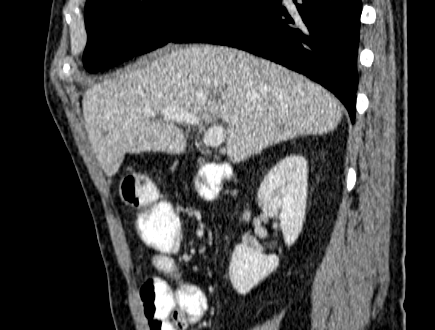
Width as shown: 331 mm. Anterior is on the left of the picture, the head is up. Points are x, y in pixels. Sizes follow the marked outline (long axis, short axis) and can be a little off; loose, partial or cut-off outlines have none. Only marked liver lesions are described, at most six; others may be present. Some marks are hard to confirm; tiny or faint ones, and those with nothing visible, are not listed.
CT of the upper abdomen with intravenous contrast, portal venous phase, sagittal reformat, soft-tissue window, W 350 L 50.
Three focal liver lesions are marked on this plane. (1) 1.8 x 1.3 cm hypoattenuating, poorly enhancing lesion in the liver, at (214, 94). (2) 0.8 cm hypoattenuating focal lesion in the right hepatic lobe, toward the back, at (280, 126). (3) Hypoattenuating lesion, 0.4 cm, in the liver, at (104, 133). Lesion 3 is too small to characterize. Lesion 1's attenuation is about 60 HU; the adjacent liver is about 105 HU.